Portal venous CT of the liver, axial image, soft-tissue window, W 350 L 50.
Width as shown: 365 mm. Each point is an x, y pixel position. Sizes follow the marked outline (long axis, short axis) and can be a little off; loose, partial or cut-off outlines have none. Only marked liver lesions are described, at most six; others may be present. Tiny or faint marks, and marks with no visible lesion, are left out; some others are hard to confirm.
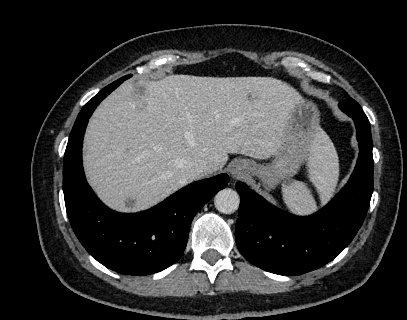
This slice shows at least three marked liver lesions. (1) Poorly enhancing, hypoattenuating lesion, 19 by 16 mm, in the liver, at (138, 91). (2) 10 by 10 mm rounded hypoattenuating lesion in the right liver lobe, toward the back, at (130, 202). (3) Oval hypoattenuating lesion, 10 by 7 mm, in the left hepatic lobe, at (251, 96). Lesion 1's attenuation is about 55 HU; the adjacent liver is about 90 HU.